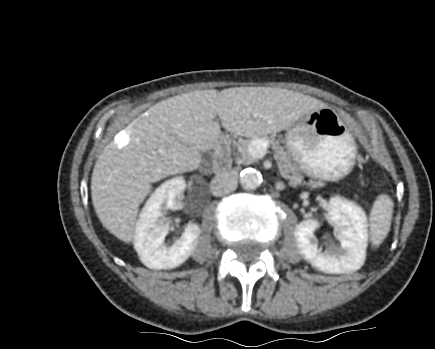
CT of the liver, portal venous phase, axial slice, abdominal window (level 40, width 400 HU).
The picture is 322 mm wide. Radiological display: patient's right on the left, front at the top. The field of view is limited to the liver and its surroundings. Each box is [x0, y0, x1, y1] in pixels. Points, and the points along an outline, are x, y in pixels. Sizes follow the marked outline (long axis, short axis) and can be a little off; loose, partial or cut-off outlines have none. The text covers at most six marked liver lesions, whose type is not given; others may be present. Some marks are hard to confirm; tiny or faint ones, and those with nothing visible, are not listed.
{"findings": "Rounded markedly hyperattenuating focal lesion in the right liver lobe, about 1.2 x 1.1 cm.", "appearance": "It contains markedly hyperattenuating material (over 300 HU) at (122, 139).", "position": "Its outline runs through 119,132 125,132 129,137 129,141 124,147 118,146 115,141 115,137.", "impression": "Rounded markedly hyperattenuating focal lesion, 1.2 cm, in the right liver lobe."}